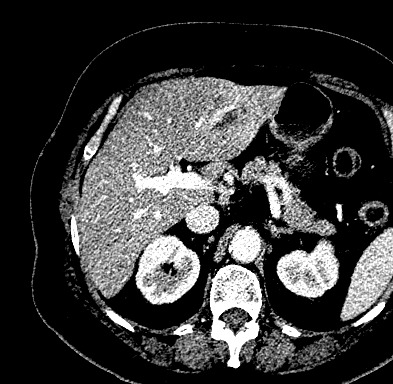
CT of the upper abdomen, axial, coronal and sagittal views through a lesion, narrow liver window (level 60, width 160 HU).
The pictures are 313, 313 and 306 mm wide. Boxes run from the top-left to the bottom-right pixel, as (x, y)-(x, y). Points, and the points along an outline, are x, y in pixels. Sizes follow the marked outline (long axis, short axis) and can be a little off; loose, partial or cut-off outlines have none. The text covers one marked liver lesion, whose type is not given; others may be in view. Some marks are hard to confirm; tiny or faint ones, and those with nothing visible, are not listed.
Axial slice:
There is a lesion in the left liver lobe. It lies at (225, 117).
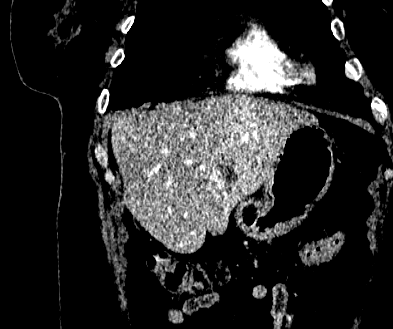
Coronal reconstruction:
It lies at (225, 176).
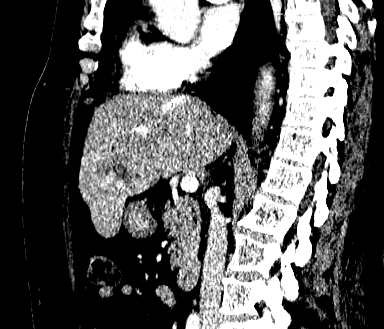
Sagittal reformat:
It lies at (117, 174).
Summary: Lesion in the left liver lobe.